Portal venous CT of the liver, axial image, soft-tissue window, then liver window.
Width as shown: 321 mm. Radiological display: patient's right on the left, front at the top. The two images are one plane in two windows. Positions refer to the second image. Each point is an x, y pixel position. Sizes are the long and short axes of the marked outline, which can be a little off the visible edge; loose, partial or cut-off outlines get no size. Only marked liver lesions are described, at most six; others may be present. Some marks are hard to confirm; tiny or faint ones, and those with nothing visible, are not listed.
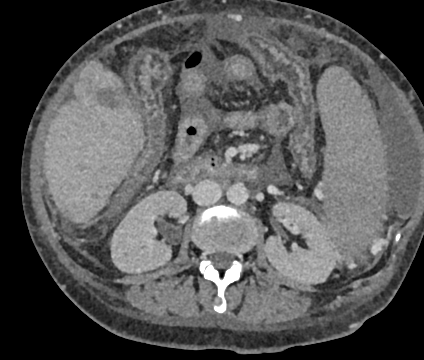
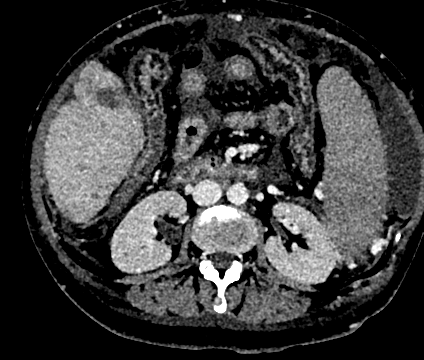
A poorly enhancing, hypoattenuating mass lesion is seen mostly in the right hepatic lobe. Its attenuation is about 45 HU; the adjacent liver is about 90 HU. It may consist of adjoining lesions. Position: (109, 97).